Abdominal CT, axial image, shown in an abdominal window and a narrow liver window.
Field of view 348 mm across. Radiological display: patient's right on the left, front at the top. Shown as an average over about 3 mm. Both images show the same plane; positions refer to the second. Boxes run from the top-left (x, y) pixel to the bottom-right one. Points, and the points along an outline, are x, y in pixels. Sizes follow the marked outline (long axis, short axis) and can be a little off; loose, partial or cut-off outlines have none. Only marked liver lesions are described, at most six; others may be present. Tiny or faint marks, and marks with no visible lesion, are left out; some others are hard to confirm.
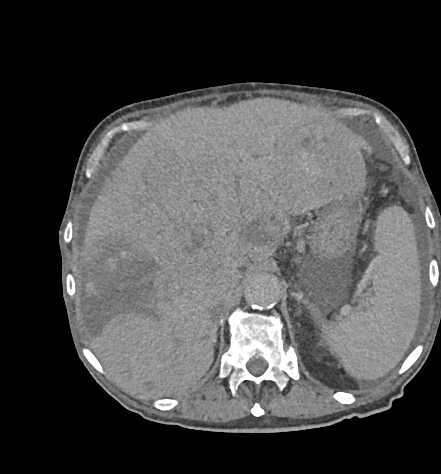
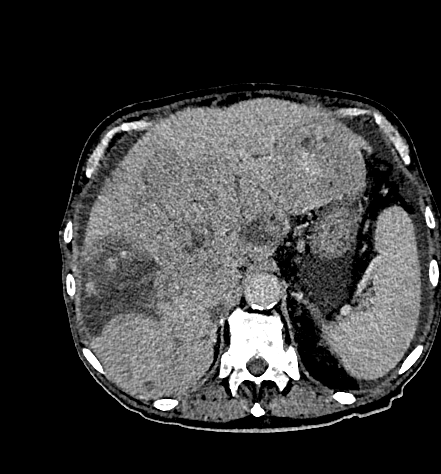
On this image: At least four marked liver lesions are seen on this slice. (1) Large heterogeneous lesion, in the right hepatic lobe, at (154, 341). (2) Large heterogeneous lesion in the liver, at (221, 196). (3) Hypoattenuating lesion, 1.4 x 1.0 cm, in the liver, outline 215,307 222,307 224,310 221,318 216,322 213,321 211,318 211,310. (4) Hypoattenuating lesion in the left lobe, at (309, 142). Lesion 1 is heterogeneous, ranging from about 20 to 80 HU.
Conclusion: Multiple liver lesions in both lobes.